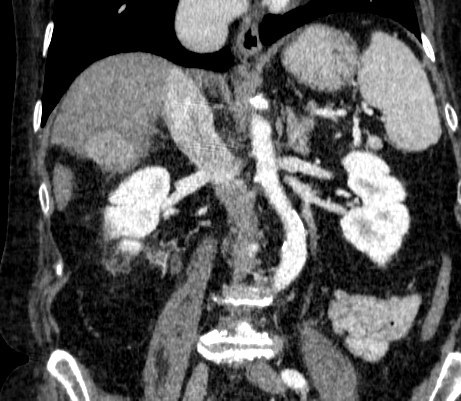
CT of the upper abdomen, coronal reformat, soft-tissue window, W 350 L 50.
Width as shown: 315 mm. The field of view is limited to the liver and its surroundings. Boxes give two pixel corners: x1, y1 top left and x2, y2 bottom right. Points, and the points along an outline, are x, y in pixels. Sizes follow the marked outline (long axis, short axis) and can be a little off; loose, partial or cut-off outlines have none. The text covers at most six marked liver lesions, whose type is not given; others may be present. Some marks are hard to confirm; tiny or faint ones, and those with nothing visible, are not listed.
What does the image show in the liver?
A hyperattenuating mass is seen in the right hepatic lobe, subcapsular; it measures about 36 x 22 mm on this plane.
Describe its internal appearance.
It is hyperattenuating to the liver parenchyma by about 35 HU (85 versus 50 HU).
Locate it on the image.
It lies within x1=86 y1=133 x2=138 y2=164.